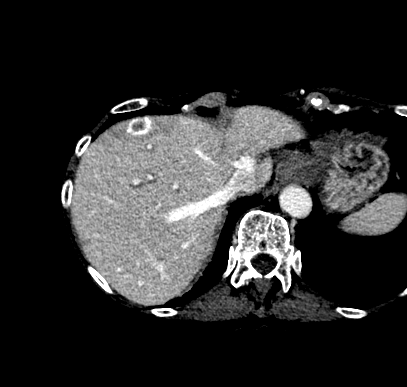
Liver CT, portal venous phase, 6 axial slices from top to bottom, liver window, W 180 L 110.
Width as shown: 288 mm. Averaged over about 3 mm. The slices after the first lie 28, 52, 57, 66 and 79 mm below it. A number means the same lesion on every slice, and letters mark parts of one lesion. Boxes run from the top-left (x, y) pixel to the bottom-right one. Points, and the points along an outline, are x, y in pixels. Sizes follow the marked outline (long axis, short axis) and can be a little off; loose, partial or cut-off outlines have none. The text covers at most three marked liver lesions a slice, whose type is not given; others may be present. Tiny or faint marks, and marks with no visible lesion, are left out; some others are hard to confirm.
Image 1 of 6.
(1) An oval hyperattenuating lesion is seen in the right liver lobe, anteriorly; it measures about 21 x 14 mm on this slice. It is hyperattenuating to the liver parenchyma by about 30 HU (155 versus 125 HU). Its bounding box is (127, 115) to (153, 136).
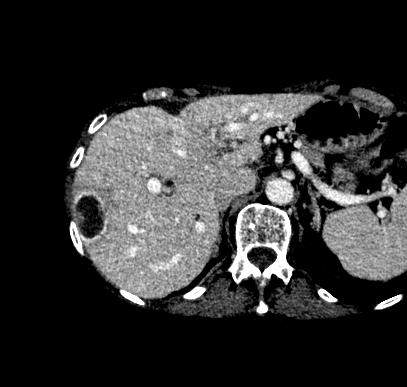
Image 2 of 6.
(2) There is an oval hypoattenuating mass lesion in the right hepatic lobe, measuring about 30 x 21 mm. It is hypoattenuating to the liver parenchyma by about 90 HU (30 versus 120 HU). It enhances only in part, measuring from about 15 to 80 HU. It lies within (75, 196) to (103, 237).
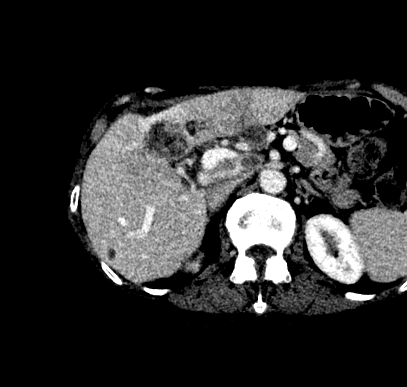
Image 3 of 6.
Three marked liver lesions are seen on this slice. (3) Hypoattenuating mass, 32 x 27 mm, mainly in the right lobe, within (145, 121) to (188, 163). (4) Hypoattenuating, poorly enhancing lesion, in the liver, at (250, 133). (5) 7 mm hypoattenuating focal lesion in the right liver lobe, toward the back, within (108, 249) to (115, 258). Lesion 5 is too small to characterize. Lesion 3 is hypoattenuating to the liver parenchyma by about 65 HU (65 versus 130 HU). It is partially enhancing, ranging from about 35 to 100 HU.
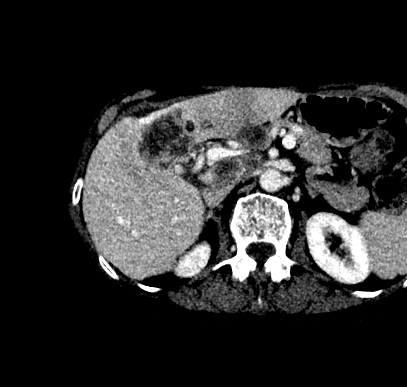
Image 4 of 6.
This slice shows two marked liver lesions. (3) 42 x 36 mm hypoattenuating mass mostly in the right hepatic lobe, within (139, 110) to (193, 167). (4) Hypoattenuating lesion, in the liver, at (248, 131). Lesion 3's attenuation is about 55 HU; the adjacent liver is about 130 HU. It enhances only in part, measuring from about 30 to 100 HU.
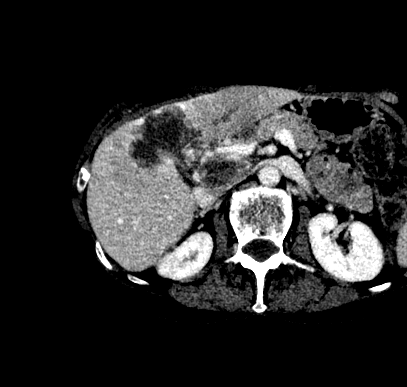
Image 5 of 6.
This slice shows two marked liver lesions. (3) Hypoattenuating lesion, 52 x 36 mm, mainly in the right lobe, within (130, 107) to (200, 168). (4) Hypoattenuating focal lesion in the liver, at (249, 131). Lesion 3 measures about 50 HU against about 125 HU in the liver around it. It is partially enhancing, ranging from about 30 to 90 HU.
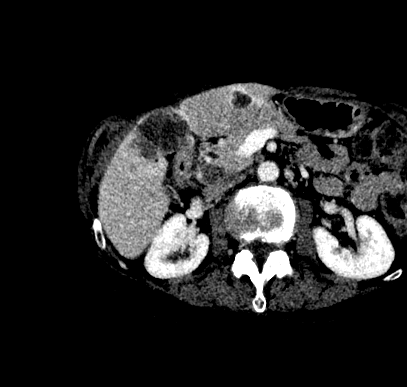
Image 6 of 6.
Two focal liver lesions are marked on this slice. (3) 43 x 32 mm hypoattenuating lesion mostly in the right hepatic lobe, within (130, 111) to (189, 160). (6) Round poorly enhancing, hypoattenuating focal lesion, 13 x 12 mm, in the left hepatic lobe, within (233, 91) to (250, 107). Lesion 3 is hypoattenuating to the liver parenchyma by about 75 HU (55 versus 130 HU). It is partially enhancing, ranging from about 30 to 95 HU.
Impression: Six marked liver lesions are seen on these slices in both lobes. The largest has a longest axial diameter of 52 mm over all slices, spans 52 mm from top to bottom and holds about 42 mL.